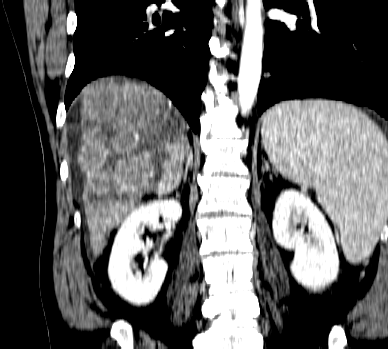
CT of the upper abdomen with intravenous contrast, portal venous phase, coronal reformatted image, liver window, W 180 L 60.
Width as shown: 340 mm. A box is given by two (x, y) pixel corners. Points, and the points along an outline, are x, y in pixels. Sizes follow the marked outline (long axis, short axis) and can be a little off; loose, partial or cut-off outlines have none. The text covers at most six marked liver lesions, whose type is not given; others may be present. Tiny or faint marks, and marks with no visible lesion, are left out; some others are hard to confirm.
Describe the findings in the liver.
There is a large heterogeneously enhancing mass lesion in the right lobe.
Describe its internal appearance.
It enhances only in part, measuring from about 25 to 85 HU.
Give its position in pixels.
Position: (113, 165).